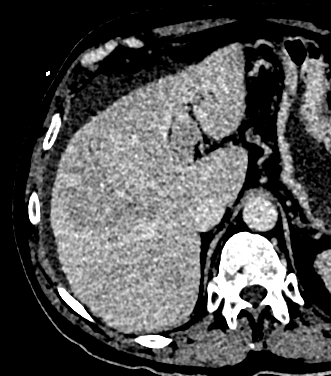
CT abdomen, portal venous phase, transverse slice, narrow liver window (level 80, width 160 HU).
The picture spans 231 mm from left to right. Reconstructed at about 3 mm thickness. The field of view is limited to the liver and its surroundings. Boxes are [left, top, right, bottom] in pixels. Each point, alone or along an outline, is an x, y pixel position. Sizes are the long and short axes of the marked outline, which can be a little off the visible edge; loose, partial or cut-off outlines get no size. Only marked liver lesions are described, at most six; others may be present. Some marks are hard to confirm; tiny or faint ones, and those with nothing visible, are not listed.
Findings: This slice shows a large mildly hypoattenuating mass in the right hepatic lobe. It is hypoattenuating to the liver parenchyma by about 15 HU (90 versus 105 HU). Position: (89, 206).
Conclusion: Large mildly hypoattenuating mass in the right hepatic lobe on this slice.